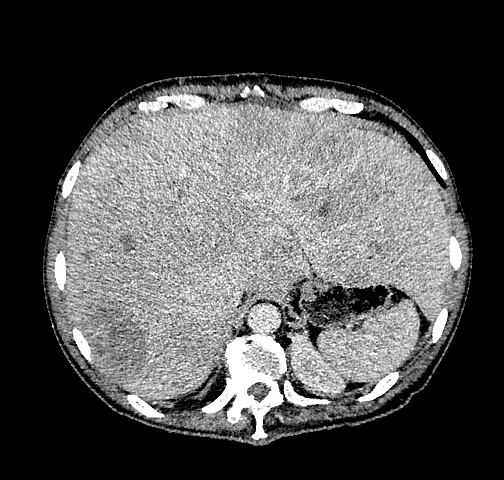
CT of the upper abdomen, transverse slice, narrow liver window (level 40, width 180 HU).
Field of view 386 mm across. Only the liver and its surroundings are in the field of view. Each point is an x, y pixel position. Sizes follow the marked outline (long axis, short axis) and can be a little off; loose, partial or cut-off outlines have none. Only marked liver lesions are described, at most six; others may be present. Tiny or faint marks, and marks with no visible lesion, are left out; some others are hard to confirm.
- Findings: At least six marked liver lesions are seen on this slice. (1) Faintly hypoattenuating mass, 58 by 40 mm, in the right hepatic lobe, toward the back, at (115, 334). (2) Large faintly hypoattenuating lesion, in the left hepatic lobe, at (329, 207). (3) Slightly hypoattenuating lesion in the left liver lobe, at (320, 154). It is larger on the slices below. (4) Hypoattenuating lesion, 12 by 10 mm, in the right hepatic lobe, at (128, 243). (5) Hypoattenuating lesion, in the left liver lobe, at (296, 179). (6) 6 mm hypoattenuating focal lesion in the right hepatic lobe, at (87, 255). Lesion 6 is too small to characterize.
- Appearance: Lesion 1 is hypoattenuating to the liver parenchyma by about 15 HU (45 versus 60 HU).
- Impression: Multiple liver lesions in both lobes. All are hypoattenuating to the liver.